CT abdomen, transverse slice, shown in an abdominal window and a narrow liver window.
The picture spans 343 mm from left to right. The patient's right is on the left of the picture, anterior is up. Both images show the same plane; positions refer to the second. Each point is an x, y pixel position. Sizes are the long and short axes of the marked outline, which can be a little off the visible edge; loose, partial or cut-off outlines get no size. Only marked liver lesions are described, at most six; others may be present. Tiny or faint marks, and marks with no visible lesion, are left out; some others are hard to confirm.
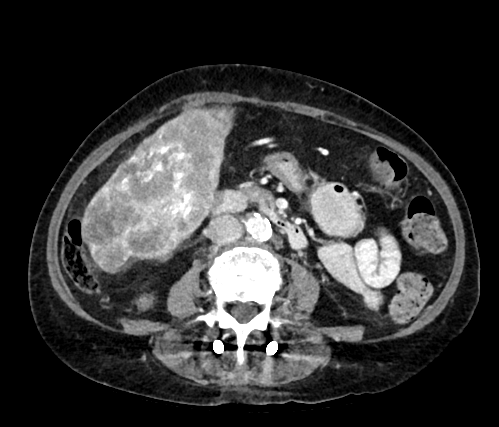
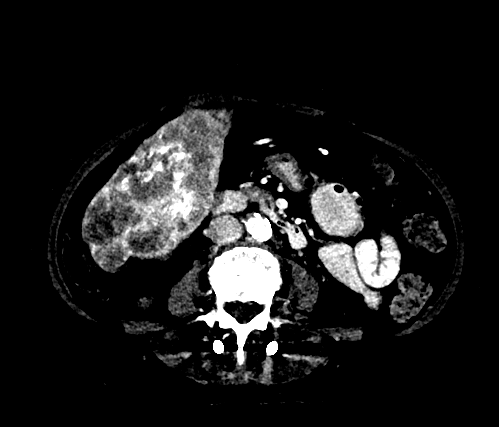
- Findings: A heterogeneous lesion is seen mainly in the right lobe; it measures about 12.5 x 6.6 cm on this slice.
- Appearance: It is heterogeneous, ranging from about 60 to 185 HU.
- Impression: Heterogeneous lesion mainly in the right lobe, 12.5 cm on this slice.